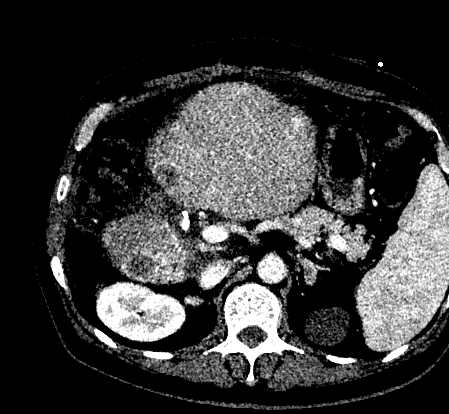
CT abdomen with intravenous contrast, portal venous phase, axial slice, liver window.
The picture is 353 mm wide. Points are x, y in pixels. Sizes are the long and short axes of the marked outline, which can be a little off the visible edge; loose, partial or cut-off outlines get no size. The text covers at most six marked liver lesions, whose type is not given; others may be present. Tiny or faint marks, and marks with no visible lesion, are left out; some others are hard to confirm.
Two focal liver lesions are marked on this slice. (1) Large hypoattenuating mass lesion, mostly in the right hepatic lobe, at (141, 248). This slice passes near its lower end. (2) Poorly enhancing, hypoattenuating lesion, 18 x 14 mm, in the liver, at (167, 174). Lesion 1's attenuation is about 75 HU; the adjacent liver is about 100 HU. It enhances unevenly, from about 40 to 115 HU.